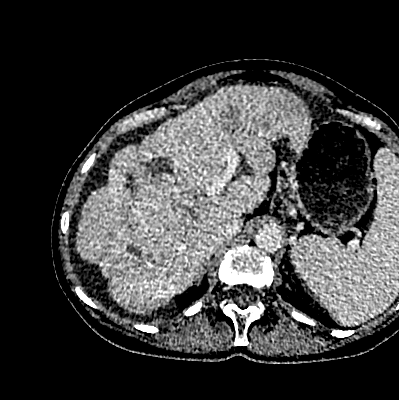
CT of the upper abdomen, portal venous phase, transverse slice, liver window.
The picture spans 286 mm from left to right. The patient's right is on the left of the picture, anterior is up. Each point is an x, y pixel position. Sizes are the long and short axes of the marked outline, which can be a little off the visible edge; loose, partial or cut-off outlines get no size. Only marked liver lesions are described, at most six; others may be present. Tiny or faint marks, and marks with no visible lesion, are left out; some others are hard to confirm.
On this image: At least three marked liver lesions are seen on this slice. (1) Lobulated hypoattenuating lesion, mainly in the right lobe, at (154, 170). (2) Hypoattenuating lesion, in the left lobe, at (233, 126). (3) Hypoattenuating lesion, 0.8 x 0.6 cm, in the right hepatic lobe, at (133, 250). Lesion 3 is too small to characterize. Lesion 1 measures about 55 HU against about 95 HU in the liver around it. It enhances only in part, measuring from about 20 to 90 HU. Its outline is notched, as when neighboring lesions touch.
Summary: Multiple liver lesions in both lobes. All are hypoattenuating to the liver.